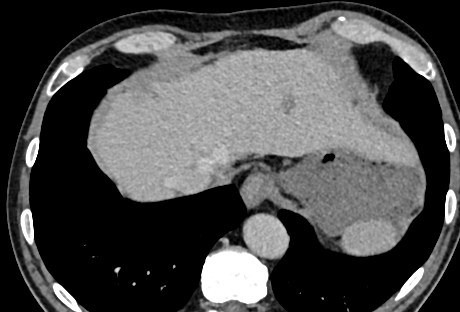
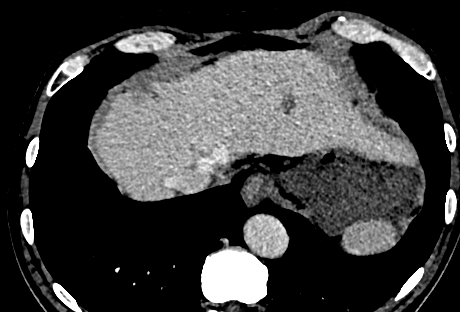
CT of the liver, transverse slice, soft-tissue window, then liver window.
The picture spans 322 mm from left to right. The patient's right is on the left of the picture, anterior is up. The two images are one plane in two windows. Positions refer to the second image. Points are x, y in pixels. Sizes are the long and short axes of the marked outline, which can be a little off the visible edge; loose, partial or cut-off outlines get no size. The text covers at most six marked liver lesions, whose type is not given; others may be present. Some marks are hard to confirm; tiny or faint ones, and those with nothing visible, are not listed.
Two marked liver lesions are seen on this slice. (1) Hypoattenuating lesion, in the liver, at (143, 85). (2) Hypoattenuating focal lesion, 1.4 x 1.0 cm, in the left lobe, at (288, 104). Lesion 1 measures about 65 HU against about 95 HU in the liver around it.